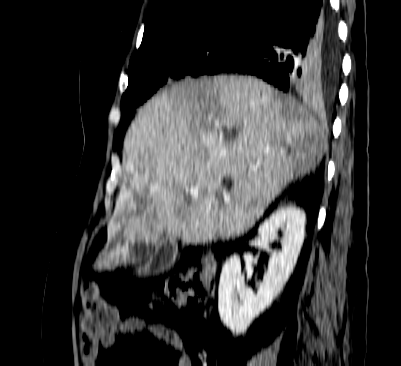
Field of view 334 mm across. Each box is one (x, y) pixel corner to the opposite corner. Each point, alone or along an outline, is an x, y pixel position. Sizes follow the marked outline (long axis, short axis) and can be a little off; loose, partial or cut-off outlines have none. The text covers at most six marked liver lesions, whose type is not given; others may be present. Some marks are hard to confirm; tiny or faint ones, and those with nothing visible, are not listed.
CT abdomen, portal venous phase, sagittal reformat, liver window, W 180 L 60.
Description: This plane shows at least seven marked areas, which belong to at least five liver lesions. (1a) Large slightly hypoattenuating part, in the liver, at (138, 207). (2a) Faintly hypoattenuating part in the right lobe, toward the back, at (302, 148). (1b) Hypoattenuating part in the liver, at (140, 250). (2b) Hypoattenuating part in the right hepatic lobe, posteriorly, at (290, 110). (3) Hypoattenuating lesion in the right liver lobe, at (229, 135). Only its margin lies in this plane. (4) 1.3 x 1.0 cm ovoid hypoattenuating lesion in the right hepatic lobe, within (222, 177) to (232, 191). Part 1a measures about 65 HU against about 80 HU in the liver around it. It could be a cluster of lesions or two adjacent lesions that have merged.
IMPRESSION: Multiple liver lesions. All are hypoattenuating to the liver.